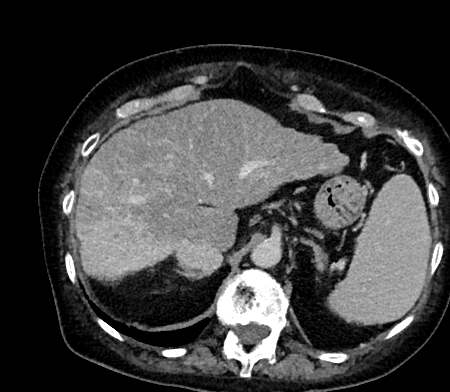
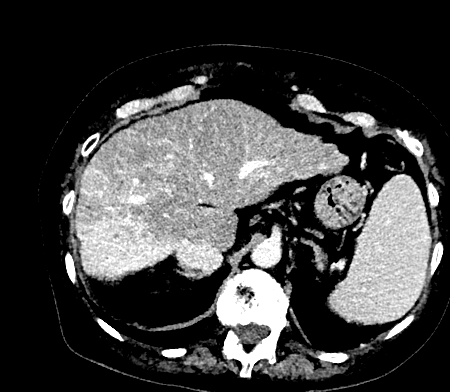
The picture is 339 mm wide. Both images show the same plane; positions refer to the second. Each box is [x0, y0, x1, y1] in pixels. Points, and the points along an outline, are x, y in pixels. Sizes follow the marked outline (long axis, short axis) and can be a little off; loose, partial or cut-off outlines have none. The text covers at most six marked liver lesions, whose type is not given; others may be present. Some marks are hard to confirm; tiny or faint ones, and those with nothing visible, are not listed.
CT abdomen, axial image, shown in an abdominal window and a narrow liver window.
Findings: A mildly hypoattenuating lesion is seen mainly in the right lobe. It is hypoattenuating to the liver parenchyma by about 10 HU (75 versus 85 HU). It lies at (168, 217).
IMPRESSION: Mildly hypoattenuating lesion mainly in the right lobe on this slice.